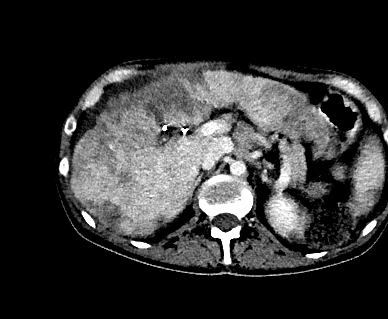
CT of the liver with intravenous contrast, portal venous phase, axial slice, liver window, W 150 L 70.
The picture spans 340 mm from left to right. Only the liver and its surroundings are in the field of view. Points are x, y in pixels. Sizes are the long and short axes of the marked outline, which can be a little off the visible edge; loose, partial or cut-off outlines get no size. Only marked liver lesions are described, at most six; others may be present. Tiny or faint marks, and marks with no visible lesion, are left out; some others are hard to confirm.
Findings: There are at least four marked areas on this slice; they are parts of at least three liver lesions. (1a) Hypoattenuating part, in the liver, at (171, 101). (1b) 31 by 21 mm hypoattenuating, poorly enhancing part in the right lobe, at (110, 214). (2) 12 by 10 mm rounded hypoattenuating focal lesion in the right lobe, at (124, 179). (3) 8 mm hypoattenuating lesion in the right lobe, at (160, 221). Part 1a measures about 55 HU against about 75 HU in the liver around it.
IMPRESSION: Multiple liver lesions. All are hypoattenuating to the liver.